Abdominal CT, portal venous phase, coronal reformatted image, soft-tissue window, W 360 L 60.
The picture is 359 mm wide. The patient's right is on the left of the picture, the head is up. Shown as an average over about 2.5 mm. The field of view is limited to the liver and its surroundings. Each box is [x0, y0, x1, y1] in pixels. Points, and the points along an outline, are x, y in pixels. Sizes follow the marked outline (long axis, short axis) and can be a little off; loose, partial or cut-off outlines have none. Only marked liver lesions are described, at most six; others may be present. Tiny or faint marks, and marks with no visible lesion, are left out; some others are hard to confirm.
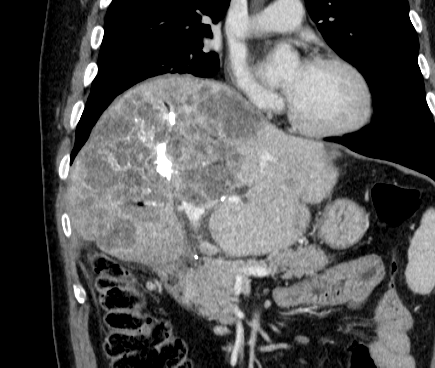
At least two marked liver lesions are seen on this plane. (1) Large heterogeneous mass lesion in the liver, at (117, 163). (2) Hypoattenuating lesion in the left hepatic lobe, at (297, 221). Only its margin lies in this plane. Lesion 1 is heterogeneous, ranging from about 40 to 140 HU. It may consist of adjoining lesions. It contains markedly hyperattenuating material (over 1000 HU) at (164, 166).